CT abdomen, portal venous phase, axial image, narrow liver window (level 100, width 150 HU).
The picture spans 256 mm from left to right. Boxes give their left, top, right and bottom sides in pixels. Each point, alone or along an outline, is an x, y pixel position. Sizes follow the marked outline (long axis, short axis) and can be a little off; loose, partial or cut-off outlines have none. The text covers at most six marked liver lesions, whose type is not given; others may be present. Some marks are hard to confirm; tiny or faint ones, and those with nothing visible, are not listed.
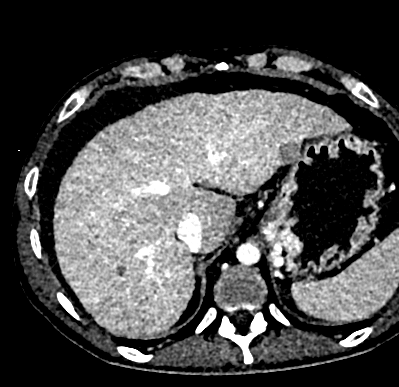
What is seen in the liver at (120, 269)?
Hypoattenuating lesion in the right lobe, posteriorly, about 6 mm. It is too small to characterize.
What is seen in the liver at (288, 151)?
Rounded hypoattenuating lesion in the left hepatic lobe, about 14 x 12 mm. It measures about 100 HU against about 130 HU in the liver around it.